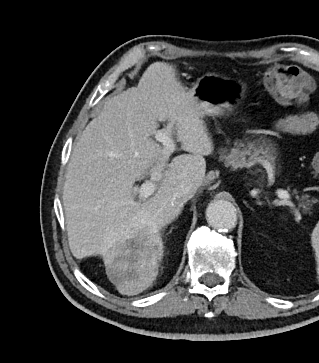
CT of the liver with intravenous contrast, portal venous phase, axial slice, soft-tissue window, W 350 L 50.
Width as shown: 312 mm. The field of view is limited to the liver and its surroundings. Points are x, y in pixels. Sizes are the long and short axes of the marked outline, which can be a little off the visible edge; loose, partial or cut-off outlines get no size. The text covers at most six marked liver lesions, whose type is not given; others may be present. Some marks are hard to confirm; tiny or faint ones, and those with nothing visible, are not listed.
{"findings": "There is a large hypoattenuating lesion in the right liver lobe, subcapsular.", "appearance": "Its attenuation is about 85 HU; the adjacent liver is about 105 HU. It shows heterogeneous contrast enhancement, from about 50 to 120 HU.", "position": "It lies at (132, 254).", "impression": "Large hypoattenuating lesion in the right liver lobe."}